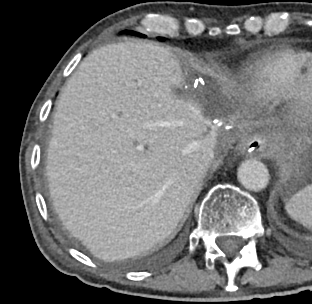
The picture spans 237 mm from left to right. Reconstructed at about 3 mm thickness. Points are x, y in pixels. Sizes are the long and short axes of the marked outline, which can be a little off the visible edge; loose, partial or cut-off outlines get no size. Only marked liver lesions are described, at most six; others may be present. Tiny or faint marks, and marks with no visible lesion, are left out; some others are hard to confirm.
CT of the upper abdomen with intravenous contrast, portal venous phase, axial slice, abdominal window (level 50, width 350 HU).
{"findings": "No marked lesion here. Liver attenuation is about 105 HU."}